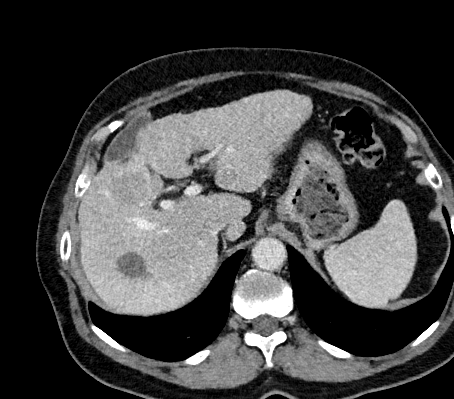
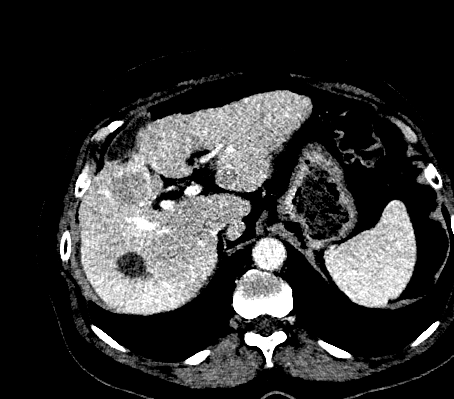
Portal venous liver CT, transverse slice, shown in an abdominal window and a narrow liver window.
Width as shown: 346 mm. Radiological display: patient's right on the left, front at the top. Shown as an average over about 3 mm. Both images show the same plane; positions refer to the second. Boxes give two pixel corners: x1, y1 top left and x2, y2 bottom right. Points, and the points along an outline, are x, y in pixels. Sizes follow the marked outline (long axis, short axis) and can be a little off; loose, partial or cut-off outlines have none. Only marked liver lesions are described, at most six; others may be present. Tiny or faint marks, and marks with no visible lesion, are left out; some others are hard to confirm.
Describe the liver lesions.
At least two marked liver lesions are seen on this slice. (1) Rounded hypoattenuating focal lesion, 28 by 26 mm, in the right lobe, within x1=111 y1=173 x2=145 y2=205. (2) 27 by 20 mm ovoid hypoattenuating lesion in the right lobe, toward the back, within x1=117 y1=252 x2=148 y2=278.
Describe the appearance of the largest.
Lesion 1's attenuation is about 90 HU; the adjacent liver is about 110 HU.